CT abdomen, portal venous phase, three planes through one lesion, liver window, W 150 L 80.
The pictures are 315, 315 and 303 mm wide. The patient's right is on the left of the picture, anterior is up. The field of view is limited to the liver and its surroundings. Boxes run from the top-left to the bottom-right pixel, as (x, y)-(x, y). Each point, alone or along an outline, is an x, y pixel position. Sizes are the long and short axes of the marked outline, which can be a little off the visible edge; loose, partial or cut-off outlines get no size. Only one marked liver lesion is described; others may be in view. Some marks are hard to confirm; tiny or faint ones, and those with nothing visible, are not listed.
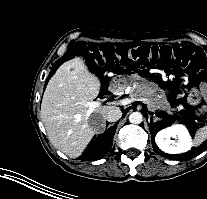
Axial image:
A hypoattenuating mass is seen in the right liver lobe; it measures about 33 by 27 mm on this slice. It is hypoattenuating to the liver parenchyma by about 40 HU (70 versus 110 HU). Position: (88, 112)-(104, 132).
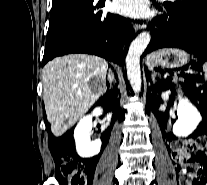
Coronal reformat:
30 by 27 mm. Position: (88, 75)-(104, 92).
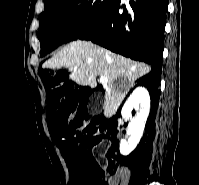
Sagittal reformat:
32 by 27 mm. Its bounding box is (112, 75)-(131, 94).
Impression: The lesion is 2.7 x 3.2 x 3.0 cm in extent (transverse x anteroposterior x craniocaudal), about 12 mL.